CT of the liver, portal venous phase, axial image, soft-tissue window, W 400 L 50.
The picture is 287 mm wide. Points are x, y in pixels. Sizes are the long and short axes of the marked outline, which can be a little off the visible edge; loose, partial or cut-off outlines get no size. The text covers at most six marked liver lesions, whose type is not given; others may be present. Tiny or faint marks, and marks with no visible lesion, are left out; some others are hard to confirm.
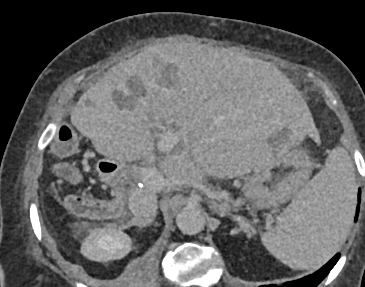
Description: This slice shows four marked liver lesions. (1) 2.9 x 2.2 cm oval hypoattenuating lesion in the liver, at (128, 97). (2) 2.4 x 1.8 cm poorly enhancing, hypoattenuating focal lesion in the liver, at (167, 75). (3) Round poorly enhancing, hypoattenuating focal lesion, in the liver, at (281, 139). This slice passes near its lower end. (4) 0.6 cm hypoattenuating lesion in the liver, at (88, 102). Lesion 4 is too small to characterize. Lesion 1 is hypoattenuating to the liver parenchyma by about 45 HU (40 versus 85 HU). It enhances only in part, measuring from about 20 to 85 HU.
Summary: Four liver lesions, the largest 2.9 cm on this slice. All are hypoattenuating to the liver.